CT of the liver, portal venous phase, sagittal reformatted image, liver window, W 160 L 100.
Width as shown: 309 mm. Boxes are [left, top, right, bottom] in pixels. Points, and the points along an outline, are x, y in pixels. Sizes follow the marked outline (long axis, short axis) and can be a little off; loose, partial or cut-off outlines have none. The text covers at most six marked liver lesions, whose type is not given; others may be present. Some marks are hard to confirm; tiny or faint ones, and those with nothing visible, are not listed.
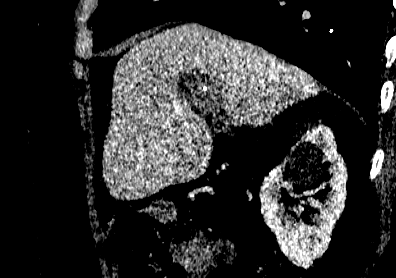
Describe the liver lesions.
This plane shows an oval hypoattenuating mass lesion in the liver, about 40 by 30 mm.
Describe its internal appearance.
It measures about 70 HU against about 110 HU in the liver around it. It is partially enhancing, ranging from about 20 to 105 HU.
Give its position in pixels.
Outline: 194,68 199,69 202,73 205,73 210,77 218,79 218,82 221,87 220,101 218,107 214,112 203,112 202,110 194,107 188,100 181,98 179,94 178,82 181,73 184,70.